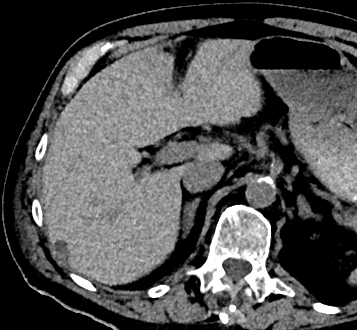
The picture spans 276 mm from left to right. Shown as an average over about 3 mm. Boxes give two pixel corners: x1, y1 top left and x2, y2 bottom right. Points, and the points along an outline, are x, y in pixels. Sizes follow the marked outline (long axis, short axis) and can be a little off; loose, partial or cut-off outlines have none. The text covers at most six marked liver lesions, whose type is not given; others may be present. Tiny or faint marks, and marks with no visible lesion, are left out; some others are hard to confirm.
CT abdomen, transverse slice, narrow liver window (level 50, width 200 HU).
FINDINGS: This slice shows a hypoattenuating lesion in the right hepatic lobe, posteriorly. Its attenuation is about 15 HU; the adjacent liver is about 60 HU. Position: (60, 247).
Conclusion: Hypoattenuating lesion in the right hepatic lobe on this slice.